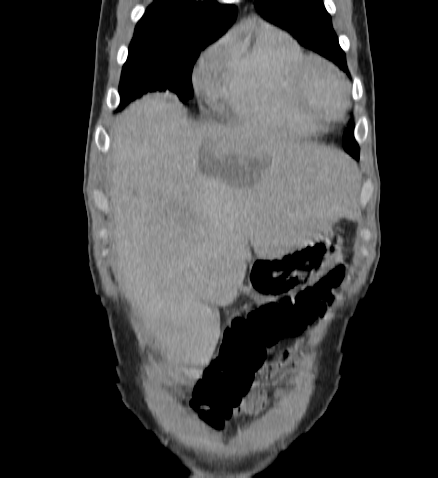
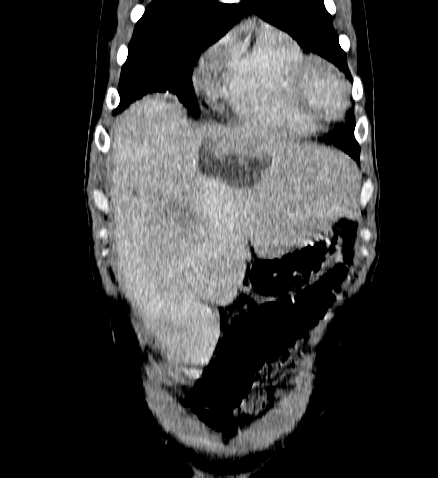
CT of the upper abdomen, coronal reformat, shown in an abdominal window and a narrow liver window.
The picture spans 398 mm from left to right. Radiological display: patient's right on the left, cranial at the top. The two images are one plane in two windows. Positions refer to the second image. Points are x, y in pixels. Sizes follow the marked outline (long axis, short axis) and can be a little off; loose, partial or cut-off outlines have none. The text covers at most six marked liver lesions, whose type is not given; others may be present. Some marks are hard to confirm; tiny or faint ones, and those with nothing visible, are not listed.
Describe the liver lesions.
This plane shows three marked liver lesions. (1) Large hypoattenuating lesion in the left lobe, at (233, 160). (2) Slightly hypoattenuating mass, mainly in the left lobe, at (183, 217). (3) 4 by 2 mm hypoattenuating lesion in the liver, at (132, 192). Lesion 3 is too small to characterize.
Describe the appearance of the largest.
Lesion 1 is hypoattenuating to the liver parenchyma by about 35 HU (45 versus 80 HU).